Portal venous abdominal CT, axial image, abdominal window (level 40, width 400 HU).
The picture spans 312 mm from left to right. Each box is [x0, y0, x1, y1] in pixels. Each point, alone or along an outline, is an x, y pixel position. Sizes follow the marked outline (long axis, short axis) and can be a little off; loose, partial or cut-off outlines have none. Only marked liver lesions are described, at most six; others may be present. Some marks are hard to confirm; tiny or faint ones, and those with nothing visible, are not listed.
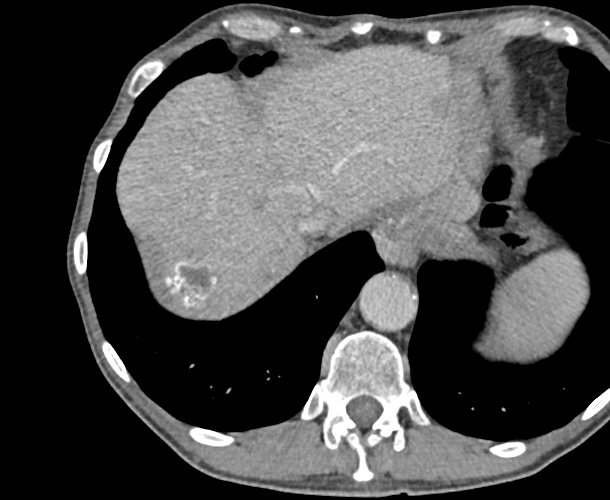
Description: Three focal liver lesions are marked on this slice. (1) Focal lesion, in the right liver lobe, at (187, 284). (2) 11 x 10 mm hypoattenuating lesion in the left liver lobe, within [432, 98, 450, 117]. (3) Rounded hypoattenuating lesion, 10 x 8 mm, in the liver, within [251, 195, 267, 212]. Lesion 1 is heterogeneous, ranging from about 25 to 185 HU.
IMPRESSION: Multiple liver lesions in both lobes.